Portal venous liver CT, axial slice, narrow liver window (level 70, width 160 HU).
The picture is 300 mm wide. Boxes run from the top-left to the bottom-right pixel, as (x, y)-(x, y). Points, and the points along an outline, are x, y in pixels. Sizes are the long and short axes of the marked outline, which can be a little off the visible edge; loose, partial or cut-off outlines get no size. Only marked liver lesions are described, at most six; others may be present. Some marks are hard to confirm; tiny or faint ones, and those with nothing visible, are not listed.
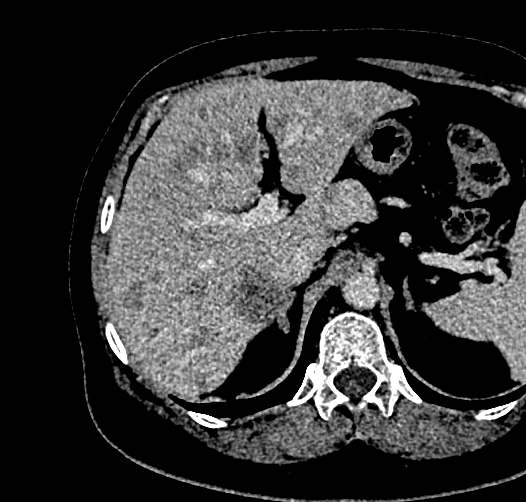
- Findings: This slice shows at least eight marked liver lesions. (1) Hypoattenuating lesion, 3.7 x 3.3 cm, mostly in the right hepatic lobe, within (226, 266)-(290, 323). (2) Faintly hypoattenuating lesion, mainly in the right lobe, at (194, 151). (3) 1.6 x 1.1 cm oval slightly hypoattenuating lesion in the right hepatic lobe, within (123, 283)-(144, 307). (4) Round hypoattenuating lesion, in the liver, at (246, 147). It is larger on the slices above. (5) Rounded hypoattenuating focal lesion, 1.2 x 1.1 cm, in the left hepatic lobe, within (270, 115)-(289, 134). (6) Round hypoattenuating lesion, 1.0 x 0.8 cm, in the right liver lobe, within (189, 282)-(204, 296).
- Appearance: Lesion 1 is hypoattenuating to the liver parenchyma by about 25 HU (55 versus 80 HU).
- Impression: Multiple liver lesions in both lobes. All are hypoattenuating to the liver.